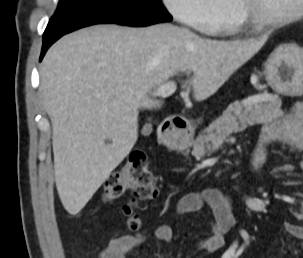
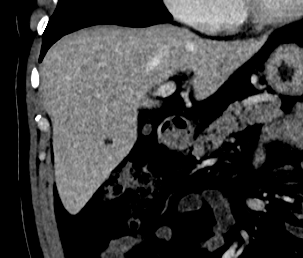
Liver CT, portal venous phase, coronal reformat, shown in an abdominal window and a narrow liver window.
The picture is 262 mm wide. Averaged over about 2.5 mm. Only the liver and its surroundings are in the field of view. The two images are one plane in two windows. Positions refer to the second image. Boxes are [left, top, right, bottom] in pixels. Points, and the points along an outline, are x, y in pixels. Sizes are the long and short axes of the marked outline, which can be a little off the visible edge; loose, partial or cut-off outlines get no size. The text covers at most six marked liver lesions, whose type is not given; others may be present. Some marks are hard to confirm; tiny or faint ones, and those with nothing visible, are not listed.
Description: This plane shows a hypoattenuating focal lesion in the right lobe, about 8 x 6 mm. It is too small to characterize. Location on the image: [104, 138, 112, 143].
IMPRESSION: Hypoattenuating focal lesion in the right lobe, up to 8 mm here.